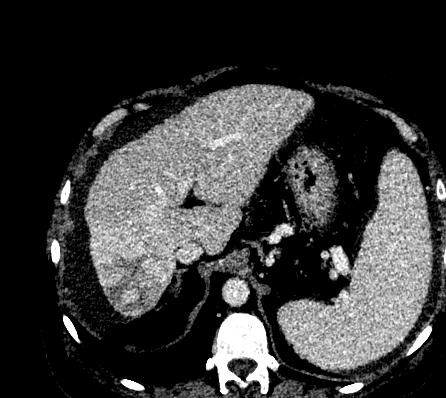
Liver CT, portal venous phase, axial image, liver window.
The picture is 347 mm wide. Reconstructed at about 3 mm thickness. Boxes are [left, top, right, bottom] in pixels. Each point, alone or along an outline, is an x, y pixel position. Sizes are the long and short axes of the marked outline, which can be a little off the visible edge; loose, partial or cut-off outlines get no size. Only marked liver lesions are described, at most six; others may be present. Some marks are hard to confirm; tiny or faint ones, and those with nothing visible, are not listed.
- Findings: A hypoattenuating mass lesion is seen in the right liver lobe, posteriorly.
- Appearance: Its attenuation is about 95 HU; the adjacent liver is about 120 HU.
- Position: (134, 284).
- Impression: Hypoattenuating mass lesion in the right liver lobe.